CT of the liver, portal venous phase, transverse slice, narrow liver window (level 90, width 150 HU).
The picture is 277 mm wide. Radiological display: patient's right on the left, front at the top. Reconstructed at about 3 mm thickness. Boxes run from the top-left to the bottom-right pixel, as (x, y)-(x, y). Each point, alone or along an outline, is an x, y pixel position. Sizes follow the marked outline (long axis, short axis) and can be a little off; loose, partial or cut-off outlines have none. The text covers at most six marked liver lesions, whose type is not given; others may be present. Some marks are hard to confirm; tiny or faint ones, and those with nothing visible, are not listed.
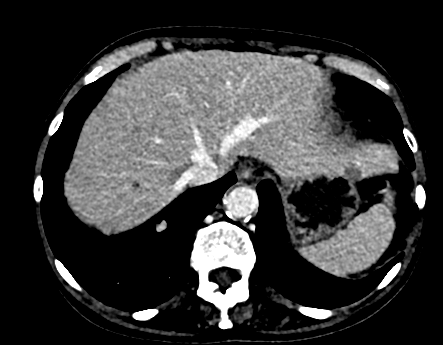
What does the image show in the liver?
There is a hypoattenuating lesion in the right hepatic lobe. This slice passes near its lower end.
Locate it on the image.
It lies at (136, 185).